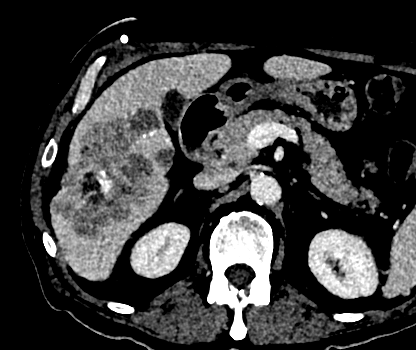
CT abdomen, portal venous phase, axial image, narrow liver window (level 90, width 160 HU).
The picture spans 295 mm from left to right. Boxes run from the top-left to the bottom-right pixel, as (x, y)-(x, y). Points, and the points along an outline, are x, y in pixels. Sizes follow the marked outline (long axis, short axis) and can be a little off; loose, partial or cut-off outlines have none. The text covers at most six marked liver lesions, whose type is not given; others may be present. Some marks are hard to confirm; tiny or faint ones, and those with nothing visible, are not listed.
This slice shows a lobulated hypoattenuating lesion mostly in the right hepatic lobe, about 10.4 x 6.0 cm overall. It measures about 75 HU against about 110 HU in the liver around it. It enhances unevenly, from about 40 to 105 HU. It could be a cluster of lesions or two adjacent lesions that have merged. Its outline runs through (140, 108) (153, 110) (161, 126) (142, 138) (137, 149) (152, 160) (159, 149) (170, 148) (172, 161) (165, 167) (153, 162) (146, 183) (148, 192) (125, 219) (110, 222) (95, 236) (78, 235) (72, 223) (54, 210) (53, 203) (79, 160) (80, 137) (93, 121) (126, 118).